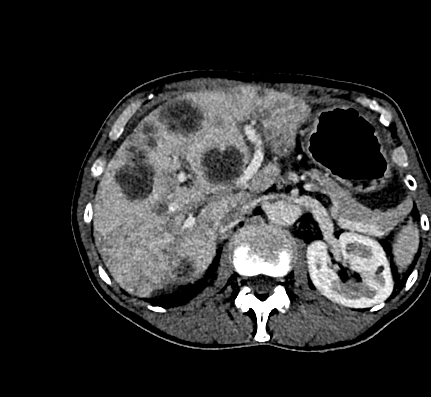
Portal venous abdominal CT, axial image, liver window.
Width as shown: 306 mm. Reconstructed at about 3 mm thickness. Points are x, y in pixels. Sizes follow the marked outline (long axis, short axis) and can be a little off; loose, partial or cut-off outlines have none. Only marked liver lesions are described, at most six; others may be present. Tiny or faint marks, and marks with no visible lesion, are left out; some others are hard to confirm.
This slice shows at least five marked areas, which belong to at least two liver lesions. (1a) Poorly enhancing, hypoattenuating part in the right hepatic lobe, 57 by 30 mm overall, at (136, 178). (1b) Poorly enhancing, hypoattenuating part, 31 by 29 mm, in the liver, at (220, 166). (1c) Hypoattenuating, poorly enhancing part, 34 by 26 mm, in the liver, at (183, 117). (2) Hypoattenuating, poorly enhancing focal lesion in the right hepatic lobe, posteriorly, at (184, 269). This slice passes near its lower end. (1d) Poorly enhancing, hypoattenuating part, 12 by 9 mm, in the right liver lobe, at (161, 207). Part 1a measures about 45 HU against about 95 HU in the liver around it. Its outline is notched, as when neighboring lesions touch.